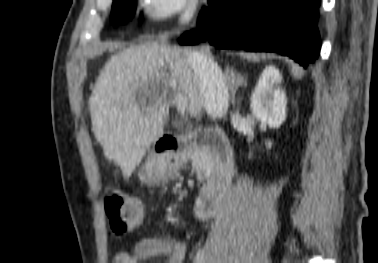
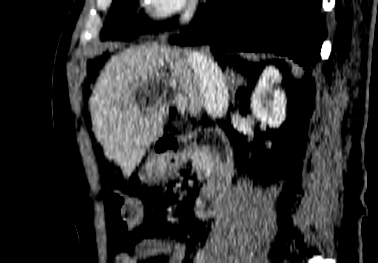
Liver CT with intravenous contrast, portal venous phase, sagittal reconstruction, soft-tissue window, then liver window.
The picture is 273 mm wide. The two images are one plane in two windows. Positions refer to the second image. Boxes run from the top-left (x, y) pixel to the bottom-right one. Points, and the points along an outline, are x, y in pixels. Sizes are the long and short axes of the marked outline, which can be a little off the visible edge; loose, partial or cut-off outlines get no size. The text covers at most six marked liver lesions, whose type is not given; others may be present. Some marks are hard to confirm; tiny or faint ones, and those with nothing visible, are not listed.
Findings: This plane shows a hypoattenuating, poorly enhancing mass in the liver, about 3.6 x 2.3 cm. Its attenuation is about 45 HU; the adjacent liver is about 90 HU. It lies within (134, 69) to (168, 113).
Summary: Hypoattenuating, poorly enhancing mass in the liver, 3.6 cm on this plane.